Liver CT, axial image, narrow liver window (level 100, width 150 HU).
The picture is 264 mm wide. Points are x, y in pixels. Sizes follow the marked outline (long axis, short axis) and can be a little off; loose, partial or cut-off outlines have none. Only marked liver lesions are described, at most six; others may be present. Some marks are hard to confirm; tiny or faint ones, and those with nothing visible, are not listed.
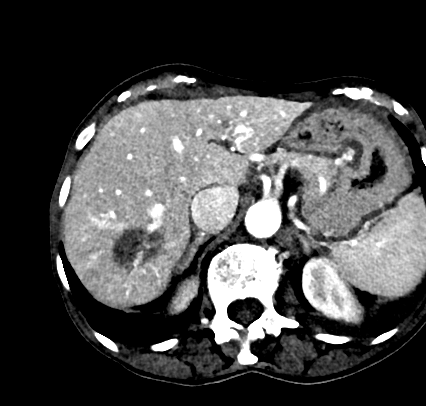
On this image: There is an ovoid hypoattenuating lesion in the right lobe, measuring about 3.4 x 2.2 cm. Its attenuation is about 65 HU; the adjacent liver is about 120 HU. It is heterogeneous, ranging from about 50 to 110 HU.
IMPRESSION: Ovoid hypoattenuating lesion in the right lobe, 3.4 cm on this slice.